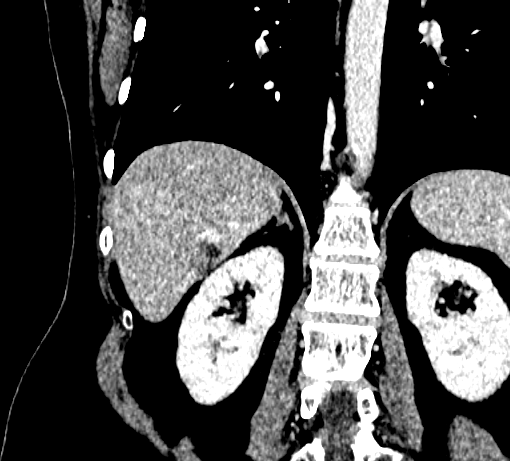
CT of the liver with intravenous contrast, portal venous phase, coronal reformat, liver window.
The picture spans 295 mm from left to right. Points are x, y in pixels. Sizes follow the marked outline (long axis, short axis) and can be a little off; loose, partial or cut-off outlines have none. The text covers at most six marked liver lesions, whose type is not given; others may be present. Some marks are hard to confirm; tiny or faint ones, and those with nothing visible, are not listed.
FINDINGS: Poorly enhancing, hypoattenuating focal lesion in the right liver lobe. It measures about 45 HU against about 85 HU in the liver around it. It lies at (208, 253).
IMPRESSION: Poorly enhancing, hypoattenuating focal lesion in the right liver lobe.